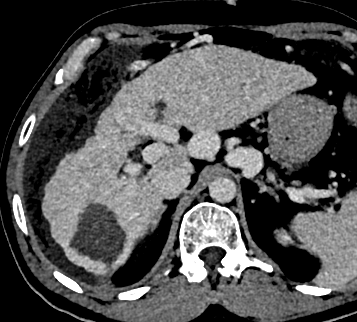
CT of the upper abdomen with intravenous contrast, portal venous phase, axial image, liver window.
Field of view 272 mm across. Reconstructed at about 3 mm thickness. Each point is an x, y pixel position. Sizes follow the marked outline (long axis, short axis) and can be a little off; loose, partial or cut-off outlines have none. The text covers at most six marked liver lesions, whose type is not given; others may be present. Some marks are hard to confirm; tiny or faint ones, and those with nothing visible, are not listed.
{"findings": "This slice shows two marked liver lesions. (1) 44 x 38 mm hypoattenuating lesion in the right hepatic lobe, toward the back, at (98, 237). (2) Hypoattenuating lesion in the liver, at (160, 105). It is larger on the slices below.", "appearance": "Lesion 1 measures about 40 HU against about 115 HU in the liver around it. It is well defined.", "impression": "Multiple liver lesions, up to 4.4 cm here."}